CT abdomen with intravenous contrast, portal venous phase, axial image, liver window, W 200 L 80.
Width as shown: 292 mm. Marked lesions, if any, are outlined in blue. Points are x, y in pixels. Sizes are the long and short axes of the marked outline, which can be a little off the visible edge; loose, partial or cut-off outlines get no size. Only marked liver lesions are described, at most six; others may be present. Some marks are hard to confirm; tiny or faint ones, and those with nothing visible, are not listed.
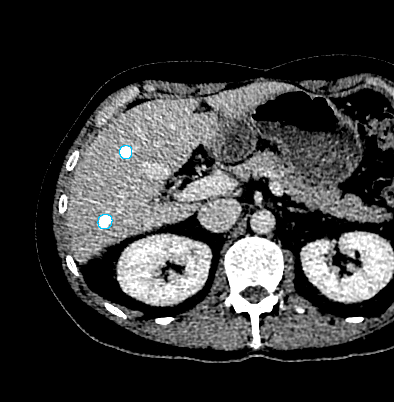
This slice shows two marked liver lesions. (1) 10 x 10 mm round markedly hyperattenuating lesion in the right liver lobe, at (104, 221). (2) Markedly hyperattenuating lesion, 9 mm, in the right liver lobe, anteriorly, at (125, 151). Lesion 2 is too small to characterize. A markedly hyperattenuating focus of over 300 HU lies within lesion 1.